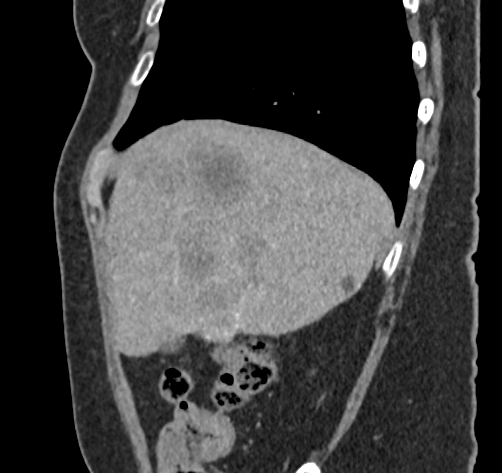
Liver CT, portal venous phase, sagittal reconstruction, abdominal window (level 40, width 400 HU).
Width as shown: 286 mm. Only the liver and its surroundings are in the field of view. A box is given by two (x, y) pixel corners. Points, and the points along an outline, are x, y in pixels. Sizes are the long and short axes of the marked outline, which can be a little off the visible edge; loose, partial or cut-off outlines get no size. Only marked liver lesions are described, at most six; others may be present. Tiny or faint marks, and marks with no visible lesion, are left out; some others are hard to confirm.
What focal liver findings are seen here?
Four marked liver lesions are seen on this plane. (1) Lobulated hypoattenuating lesion in the right hepatic lobe, 69 by 36 mm overall, outline (196, 137) (204, 137) (218, 144) (232, 147) (244, 156) (250, 167) (250, 188) (242, 199) (220, 206) (201, 201) (188, 187) (169, 194) (150, 181) (139, 181) (134, 178) (133, 165) (146, 147) (151, 147) (161, 156) (185, 160). (2) Hypoattenuating mass lesion, 50 by 22 mm, in the right lobe, outline (183, 233) (197, 233) (207, 238) (218, 263) (216, 280) (229, 289) (230, 301) (227, 308) (212, 311) (211, 309) (203, 308) (197, 302) (197, 286) (183, 276) (179, 264) (177, 238). (3) Hypoattenuating lesion, 21 by 16 mm, in the right hepatic lobe, outline (243, 237) (260, 238) (265, 244) (265, 248) (254, 271) (247, 271) (239, 264) (239, 244). (4) 11 by 9 mm hypoattenuating focal lesion in the right hepatic lobe, abutting the liver capsule, outline (346, 275) (351, 275) (355, 281) (355, 288) (351, 292) (344, 292) (340, 285) (343, 277).
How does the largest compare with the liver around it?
Lesion 1's attenuation is about 55 HU; the adjacent liver is about 80 HU. It enhances only in part, measuring from about 20 to 75 HU. It may consist of adjoining lesions.